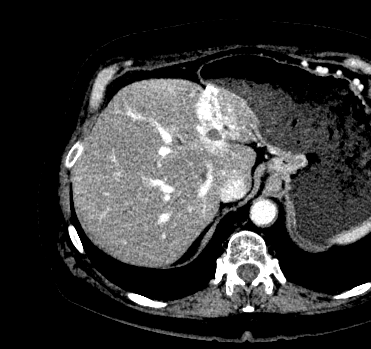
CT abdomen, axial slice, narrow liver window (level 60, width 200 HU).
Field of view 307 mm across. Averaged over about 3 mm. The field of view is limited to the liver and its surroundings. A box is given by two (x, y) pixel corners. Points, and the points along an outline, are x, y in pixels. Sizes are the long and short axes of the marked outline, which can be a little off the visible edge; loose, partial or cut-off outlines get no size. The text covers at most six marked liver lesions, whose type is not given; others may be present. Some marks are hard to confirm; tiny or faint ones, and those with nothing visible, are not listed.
{"findings": "There is a hypoattenuating lesion in the liver, measuring about 10 by 9 mm.", "position": "It lies within (207, 129)-(219, 139).", "impression": "Hypoattenuating lesion, 1.0 cm, in the liver."}